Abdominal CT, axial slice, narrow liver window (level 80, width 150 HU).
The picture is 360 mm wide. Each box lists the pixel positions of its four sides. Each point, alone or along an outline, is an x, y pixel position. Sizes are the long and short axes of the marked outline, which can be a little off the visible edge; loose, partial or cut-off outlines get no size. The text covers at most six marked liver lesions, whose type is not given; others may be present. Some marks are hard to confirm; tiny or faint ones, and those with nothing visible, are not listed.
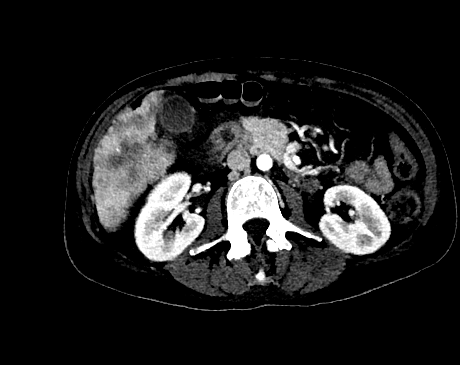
{"findings": "A large lobulated slightly hypoattenuating lesion is seen in the right hepatic lobe. It is larger on the slices above.", "appearance": "It measures about 80 HU against about 95 HU in the liver around it. It may consist of adjoining lesions.", "position": "It lies at (121, 168).", "impression": "Large lobulated slightly hypoattenuating lesion in the right hepatic lobe."}